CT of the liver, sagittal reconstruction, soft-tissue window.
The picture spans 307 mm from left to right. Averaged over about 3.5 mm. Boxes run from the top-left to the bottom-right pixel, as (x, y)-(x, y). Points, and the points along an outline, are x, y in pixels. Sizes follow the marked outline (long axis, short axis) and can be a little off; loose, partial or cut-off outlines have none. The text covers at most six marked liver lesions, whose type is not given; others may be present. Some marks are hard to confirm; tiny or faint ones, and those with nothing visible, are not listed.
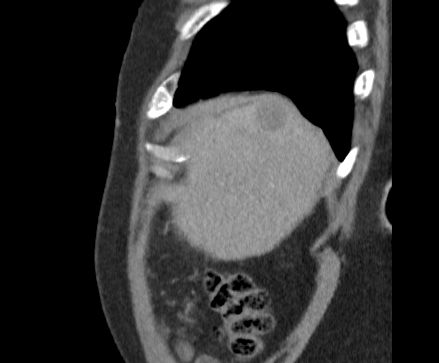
Description: This plane shows a hypoattenuating focal lesion in the right lobe, about 23 x 20 mm. It is hypoattenuating to the liver parenchyma by about 25 HU (60 versus 85 HU). Position: (256, 100)-(285, 131).
Conclusion: Hypoattenuating focal lesion in the right lobe, 2.3 cm on this plane.